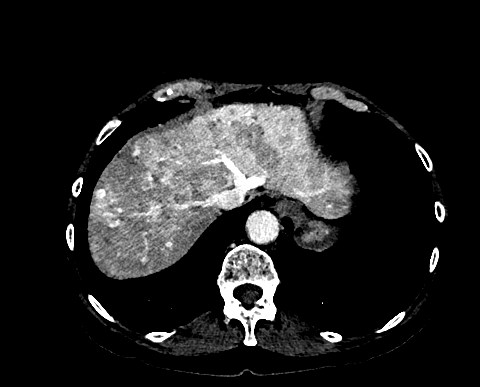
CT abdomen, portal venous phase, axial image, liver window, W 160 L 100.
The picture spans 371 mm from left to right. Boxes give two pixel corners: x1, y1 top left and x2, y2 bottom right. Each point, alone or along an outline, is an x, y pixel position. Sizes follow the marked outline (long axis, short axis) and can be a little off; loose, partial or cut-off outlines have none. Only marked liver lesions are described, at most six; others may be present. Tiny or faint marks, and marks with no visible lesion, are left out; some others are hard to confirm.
FINDINGS: At least two marked liver lesions are seen on this slice. (1) 47 x 21 mm hypoattenuating mass lesion in the left liver lobe, outline 234,123 260,125 263,130 264,139 278,153 280,161 277,166 272,169 266,169 261,166 258,163 255,155 248,148 237,141 232,128 232,125. (2) Slightly hypoattenuating lesion in the left liver lobe, at (317, 173). Lesion 1 is hypoattenuating to the liver parenchyma by about 30 HU (105 versus 135 HU).
Impression: Multiple liver lesions in the left lobe, up to 4.7 cm here.